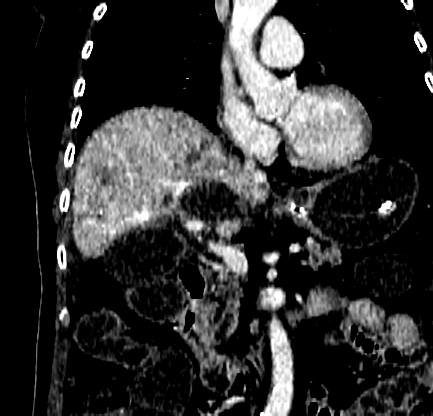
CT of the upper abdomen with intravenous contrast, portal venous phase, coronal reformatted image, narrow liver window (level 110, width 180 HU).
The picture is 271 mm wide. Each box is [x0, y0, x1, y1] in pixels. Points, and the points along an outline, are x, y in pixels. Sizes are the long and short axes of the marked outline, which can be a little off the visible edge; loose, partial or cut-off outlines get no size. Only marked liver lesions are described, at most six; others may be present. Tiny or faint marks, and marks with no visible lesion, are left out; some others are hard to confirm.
Description: This plane shows four marked areas, which belong to two liver lesions. (1a) 3.7 x 2.9 cm hypoattenuating part in the liver, within [179, 176, 237, 223]. (1b) Hypoattenuating part in the liver, at (192, 156). (1c) 0.9 x 0.7 cm hypoattenuating part in the liver, within [162, 195, 172, 207]. (2) Hypoattenuating lesion in the right hepatic lobe, at (104, 180). This plane passes near its edge. Part 1a's attenuation is about 30 HU; the adjacent liver is about 115 HU. It enhances only in part. It is well circumscribed.
Summary: Multiple liver lesions. All are hypoattenuating to the liver.